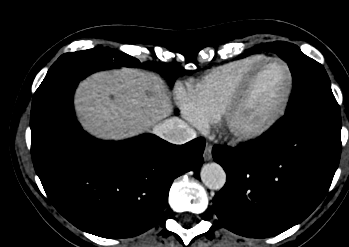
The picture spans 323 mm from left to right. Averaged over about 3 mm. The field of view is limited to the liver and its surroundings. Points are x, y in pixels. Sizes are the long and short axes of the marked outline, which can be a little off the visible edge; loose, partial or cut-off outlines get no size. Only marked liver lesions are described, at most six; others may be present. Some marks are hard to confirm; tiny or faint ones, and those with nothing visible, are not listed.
CT of the upper abdomen, portal venous phase, transverse slice, narrow liver window (level 100, width 200 HU).
Two marked liver lesions are seen on this slice. (1) Hypoattenuating lesion, 6 mm, in the liver, at (148, 92). (2) Hypoattenuating lesion, 5 mm, in the liver, at (111, 96). Both are too small to characterize.